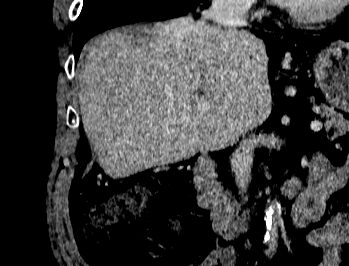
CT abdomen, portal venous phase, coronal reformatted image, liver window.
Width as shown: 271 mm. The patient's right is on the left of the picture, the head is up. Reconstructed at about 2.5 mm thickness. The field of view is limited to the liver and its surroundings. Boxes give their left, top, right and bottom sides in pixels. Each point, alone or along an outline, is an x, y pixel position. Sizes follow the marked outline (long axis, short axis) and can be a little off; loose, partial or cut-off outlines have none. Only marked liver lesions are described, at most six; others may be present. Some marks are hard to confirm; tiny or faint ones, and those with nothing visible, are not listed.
Description: No marked lesion here.